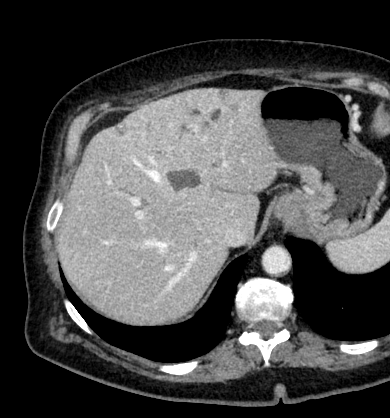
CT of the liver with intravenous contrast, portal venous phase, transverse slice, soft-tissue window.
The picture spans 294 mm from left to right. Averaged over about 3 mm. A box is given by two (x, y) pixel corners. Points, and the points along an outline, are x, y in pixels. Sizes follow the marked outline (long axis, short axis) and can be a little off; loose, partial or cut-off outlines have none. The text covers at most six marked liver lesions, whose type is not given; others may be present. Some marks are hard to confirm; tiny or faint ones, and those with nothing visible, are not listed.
On this image: Four focal liver lesions are marked on this slice. (1) 24 by 15 mm hypoattenuating lesion in the liver, outline (184, 170) (193, 171) (198, 176) (199, 183) (195, 186) (184, 186) (179, 189) (175, 189) (170, 182) (169, 174) (171, 172). (2) Oval hypoattenuating lesion, 10 by 7 mm, in the left liver lobe, outline (215, 109) (219, 109) (220, 114) (216, 120) (213, 120) (210, 118) (210, 114). (3) 5 mm hypoattenuating lesion in the liver, within (193, 109)-(198, 114). (4) Hypoattenuating lesion in the right liver lobe, anteriorly, at (121, 131). At this size, lesion 3 is too small to characterize. Lesion 1's attenuation is about 25 HU; the adjacent liver is about 120 HU. It is well defined.
IMPRESSION: Four liver lesions in both lobes, the largest 2.4 cm on this slice. All are hypoattenuating to the liver.